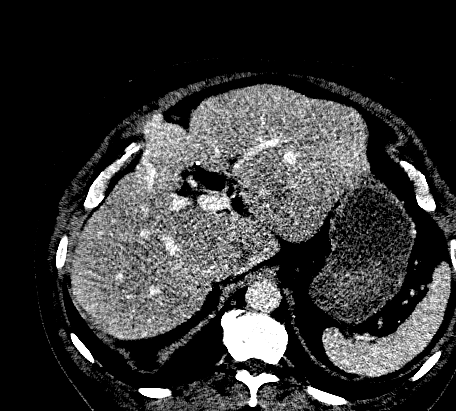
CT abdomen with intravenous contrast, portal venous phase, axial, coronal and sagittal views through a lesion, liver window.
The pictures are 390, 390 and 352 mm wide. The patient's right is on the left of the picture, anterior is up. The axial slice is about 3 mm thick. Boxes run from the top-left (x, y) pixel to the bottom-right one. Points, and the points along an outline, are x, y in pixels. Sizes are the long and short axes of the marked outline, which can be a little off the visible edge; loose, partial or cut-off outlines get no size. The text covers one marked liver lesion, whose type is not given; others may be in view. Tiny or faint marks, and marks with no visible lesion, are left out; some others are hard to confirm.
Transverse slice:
This slice shows a hypoattenuating lesion in the liver. Its attenuation is about 60 HU; the adjacent liver is about 85 HU. It is partially enhancing, ranging from about 20 to 100 HU. It lies at (239, 255).
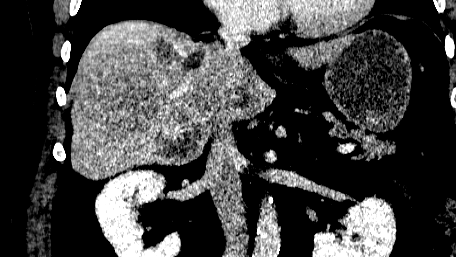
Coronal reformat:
23 by 22 mm. Outline: 238,84 246,84 249,88 251,95 249,103 246,107 243,108 233,107 230,104 229,97 226,93 227,90 233,88 235,85.
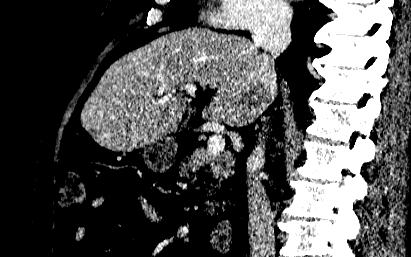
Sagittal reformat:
23 by 22 mm. Outline: 258,83 262,84 267,92 268,102 262,107 257,108 249,107 242,100 243,94 248,91 253,85.
Summary: Hypoattenuating lesion in the liver.